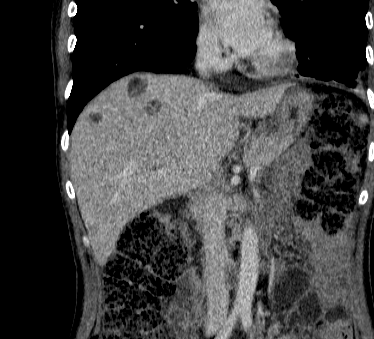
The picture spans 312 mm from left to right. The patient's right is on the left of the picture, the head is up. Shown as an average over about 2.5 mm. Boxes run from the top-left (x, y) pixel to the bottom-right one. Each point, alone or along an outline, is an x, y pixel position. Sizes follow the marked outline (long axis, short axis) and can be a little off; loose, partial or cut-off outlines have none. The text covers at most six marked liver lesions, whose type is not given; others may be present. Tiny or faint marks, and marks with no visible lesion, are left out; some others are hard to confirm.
Liver CT, coronal reformatted image, liver window.
Three focal liver lesions are marked on this plane. (1) Round hypoattenuating focal lesion, 1.9 x 1.8 cm, in the right liver lobe, within (127, 77) to (146, 97). (2) 1.5 x 1.2 cm hypoattenuating focal lesion in the liver, within (145, 100) to (161, 114). (3) Hypoattenuating lesion, 1.2 x 1.0 cm, in the right liver lobe, within (88, 113) to (101, 123). Lesion 1's attenuation is about 40 HU; the adjacent liver is about 90 HU.